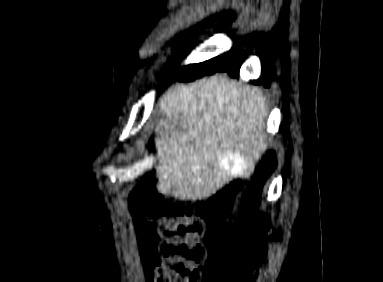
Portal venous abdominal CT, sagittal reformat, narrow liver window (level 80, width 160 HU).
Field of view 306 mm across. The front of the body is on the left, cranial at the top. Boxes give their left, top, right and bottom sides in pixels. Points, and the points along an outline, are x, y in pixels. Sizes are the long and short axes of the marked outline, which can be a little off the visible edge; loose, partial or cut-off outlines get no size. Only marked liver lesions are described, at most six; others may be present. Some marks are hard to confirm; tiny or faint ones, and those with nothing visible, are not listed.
This plane shows two marked liver lesions. (1) Hyperattenuating lesion in the right lobe, at (230, 162). (2) Slightly hypoattenuating lesion, in the right hepatic lobe, at (178, 121). Lesion 1 measures about 145 HU against about 105 HU in the liver around it.